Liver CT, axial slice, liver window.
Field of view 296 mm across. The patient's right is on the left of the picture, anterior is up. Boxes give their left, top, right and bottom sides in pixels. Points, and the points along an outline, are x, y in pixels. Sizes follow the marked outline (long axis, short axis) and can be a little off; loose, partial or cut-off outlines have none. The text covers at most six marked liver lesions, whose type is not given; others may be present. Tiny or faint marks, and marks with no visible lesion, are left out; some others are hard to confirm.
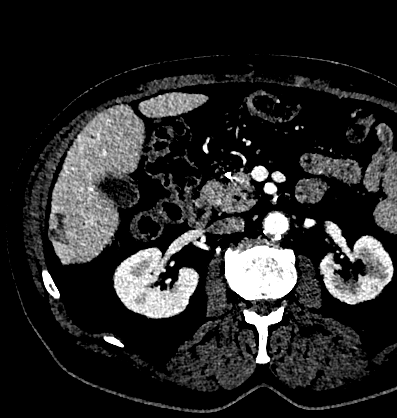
Findings: Hypoattenuating focal lesion in the right liver lobe. It is larger on the slices above. Its attenuation is about 55 HU; the adjacent liver is about 105 HU. Location on the image: (58, 232).
Summary: Hypoattenuating focal lesion in the right liver lobe.